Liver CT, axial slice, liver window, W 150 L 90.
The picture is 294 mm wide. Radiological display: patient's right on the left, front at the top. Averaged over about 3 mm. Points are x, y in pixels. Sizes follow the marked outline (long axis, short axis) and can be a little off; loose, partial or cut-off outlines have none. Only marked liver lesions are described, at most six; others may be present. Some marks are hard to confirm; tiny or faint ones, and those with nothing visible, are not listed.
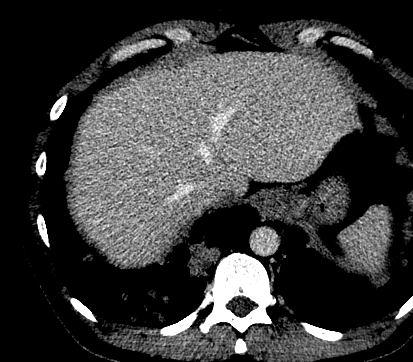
FINDINGS: A hypoattenuating lesion is seen in the liver, subcapsular. Its attenuation is about 55 HU; the adjacent liver is about 90 HU. Location on the image: (229, 198).
Summary: Hypoattenuating lesion in the liver on this slice.